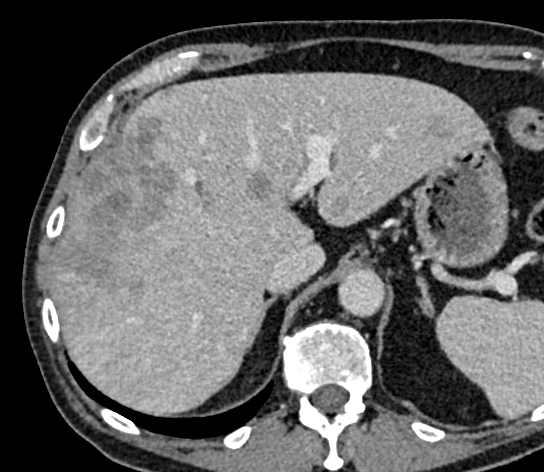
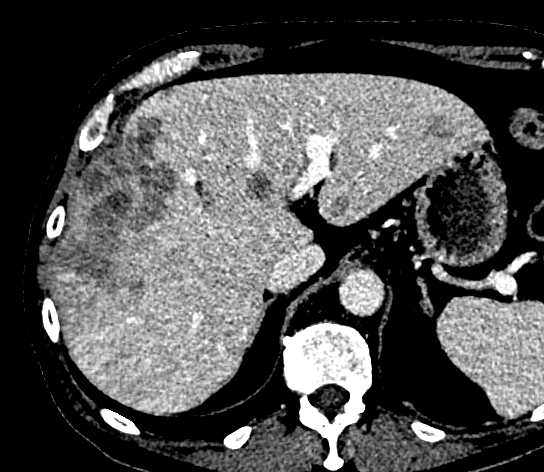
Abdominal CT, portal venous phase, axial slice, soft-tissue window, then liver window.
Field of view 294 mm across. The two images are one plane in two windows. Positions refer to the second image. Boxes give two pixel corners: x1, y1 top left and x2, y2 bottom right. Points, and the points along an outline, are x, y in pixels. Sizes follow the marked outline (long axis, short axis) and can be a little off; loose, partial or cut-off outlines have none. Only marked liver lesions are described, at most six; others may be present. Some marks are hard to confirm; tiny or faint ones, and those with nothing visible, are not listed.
- Findings: This slice shows four marked liver lesions. (1) Hypoattenuating lesion in the right lobe, 98 x 50 mm overall, outline 147,116 161,122 155,155 177,180 158,218 141,231 129,228 122,233 121,274 140,280 142,287 137,292 125,287 111,292 84,282 61,266 57,253 67,239 83,231 90,208 78,189 79,175 105,145. (2) 15 x 14 mm rounded poorly enhancing, hypoattenuating focal lesion in the liver, outline 255,173 266,175 272,183 272,192 264,199 256,198 248,191 248,181. (3) Hypoattenuating focal lesion, in the left liver lobe, at (436, 127). It is larger on the slices below. (4) Hypoattenuating focal lesion, in the left lobe, at (340, 207). It is larger on the slices above.
- Appearance: Lesion 1 measures about 65 HU against about 100 HU in the liver around it. It could be a cluster of lesions or two adjacent lesions that have merged.
- Impression: Four liver lesions in both lobes, the largest 9.8 cm on this slice. All are hypoattenuating to the liver.